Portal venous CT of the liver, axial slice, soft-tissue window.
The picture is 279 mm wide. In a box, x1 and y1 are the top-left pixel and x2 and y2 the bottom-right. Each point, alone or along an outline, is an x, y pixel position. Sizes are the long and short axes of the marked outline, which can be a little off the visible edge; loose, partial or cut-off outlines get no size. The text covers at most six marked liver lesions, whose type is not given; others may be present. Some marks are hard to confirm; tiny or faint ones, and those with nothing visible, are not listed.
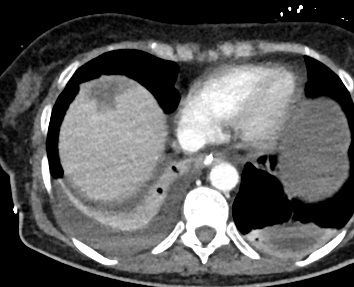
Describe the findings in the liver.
This slice shows an ovoid hypoattenuating, poorly enhancing lesion mainly in the right lobe, abutting the liver capsule, about 33 x 24 mm.
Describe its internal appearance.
It is hypoattenuating to the liver parenchyma by about 75 HU (50 versus 125 HU).
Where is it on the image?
Its bounding box is x1=86 y1=79 x2=126 y2=109.